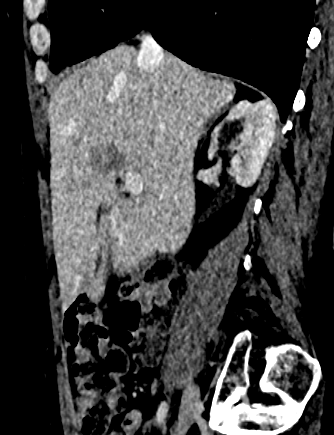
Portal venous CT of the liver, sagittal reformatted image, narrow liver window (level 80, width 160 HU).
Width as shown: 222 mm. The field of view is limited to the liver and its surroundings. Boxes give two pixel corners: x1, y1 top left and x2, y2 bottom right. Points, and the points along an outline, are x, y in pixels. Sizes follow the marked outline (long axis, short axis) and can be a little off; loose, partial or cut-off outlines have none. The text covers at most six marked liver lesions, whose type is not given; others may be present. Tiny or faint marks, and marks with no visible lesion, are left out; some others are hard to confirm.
On this image: This plane shows a hypoattenuating focal lesion in the liver, about 24 by 21 mm. Its attenuation is about 65 HU; the adjacent liver is about 95 HU. Its outline runs through 105,143 112,143 123,152 123,165 115,171 100,172 94,169 90,163 91,149 94,146 104,145.
Conclusion: Hypoattenuating focal lesion in the liver, 2.4 cm on this plane.